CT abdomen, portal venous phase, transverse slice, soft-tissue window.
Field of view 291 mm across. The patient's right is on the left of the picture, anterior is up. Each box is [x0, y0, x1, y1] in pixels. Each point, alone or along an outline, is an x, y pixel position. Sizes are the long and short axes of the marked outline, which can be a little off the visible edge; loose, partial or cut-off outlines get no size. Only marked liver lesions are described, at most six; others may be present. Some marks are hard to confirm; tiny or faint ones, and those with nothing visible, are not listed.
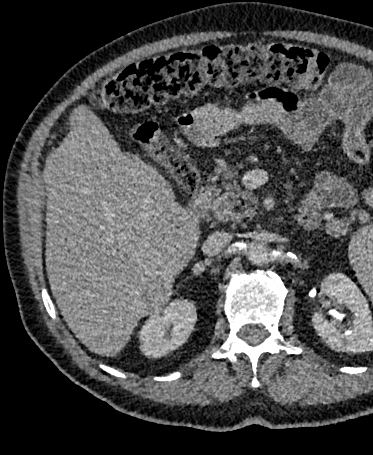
FINDINGS: A hypoattenuating lesion is seen in the right lobe. Its attenuation is about 60 HU; the adjacent liver is about 80 HU. Position: (154, 295).
Conclusion: Hypoattenuating lesion in the right lobe.